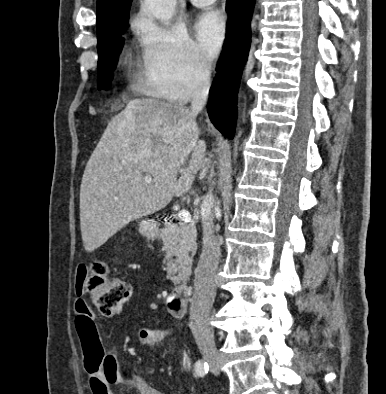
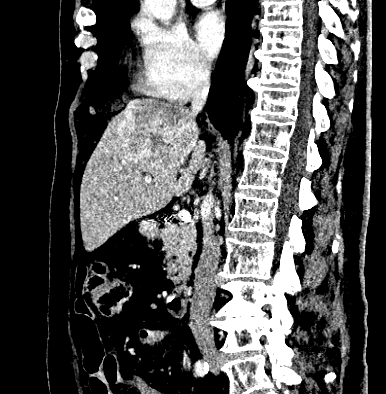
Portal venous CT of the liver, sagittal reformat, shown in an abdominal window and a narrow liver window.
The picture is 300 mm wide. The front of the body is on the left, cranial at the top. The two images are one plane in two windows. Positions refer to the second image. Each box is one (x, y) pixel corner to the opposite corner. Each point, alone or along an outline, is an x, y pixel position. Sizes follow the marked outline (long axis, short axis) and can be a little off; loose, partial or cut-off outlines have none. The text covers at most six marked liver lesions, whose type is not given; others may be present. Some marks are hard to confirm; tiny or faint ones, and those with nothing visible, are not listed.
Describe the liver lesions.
There is a large lesion with heterogeneous contrast enhancement mostly in the left hepatic lobe.
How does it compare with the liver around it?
It may consist of adjoining lesions.
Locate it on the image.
Location on the image: (149, 118).